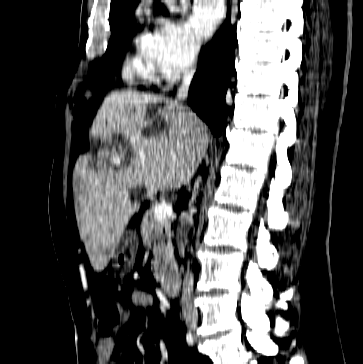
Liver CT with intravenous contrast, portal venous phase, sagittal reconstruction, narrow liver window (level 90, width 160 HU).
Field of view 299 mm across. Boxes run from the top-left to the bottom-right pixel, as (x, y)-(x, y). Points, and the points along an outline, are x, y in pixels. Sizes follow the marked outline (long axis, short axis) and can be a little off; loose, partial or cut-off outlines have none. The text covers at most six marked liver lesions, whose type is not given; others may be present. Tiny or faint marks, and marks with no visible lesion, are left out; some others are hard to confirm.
This plane shows three marked areas, which belong to two liver lesions. (1a) Hypoattenuating part, in the left hepatic lobe, at (116, 153). (1b) 33 by 21 mm hypoattenuating, poorly enhancing part mostly in the left hepatic lobe, outline (147, 103) (165, 103) (163, 114) (166, 121) (166, 129) (164, 130) (164, 132) (160, 132) (159, 135) (149, 135) (148, 139) (146, 135) (142, 135) (142, 127) (144, 126) (145, 123) (144, 115). (2) 16 by 15 mm round poorly enhancing, hypoattenuating focal lesion in the left liver lobe, outline (135, 185) (142, 185) (142, 187) (145, 188) (146, 196) (145, 199) (142, 200) (142, 202) (132, 202) (132, 200) (130, 199) (129, 193) (130, 188) (134, 188). Part 1a's attenuation is about 70 HU; the adjacent liver is about 110 HU. It is partially enhancing, ranging from about 35 to 115 HU.